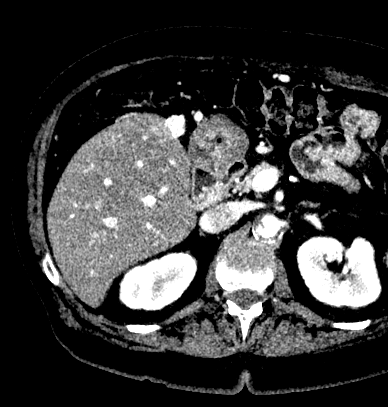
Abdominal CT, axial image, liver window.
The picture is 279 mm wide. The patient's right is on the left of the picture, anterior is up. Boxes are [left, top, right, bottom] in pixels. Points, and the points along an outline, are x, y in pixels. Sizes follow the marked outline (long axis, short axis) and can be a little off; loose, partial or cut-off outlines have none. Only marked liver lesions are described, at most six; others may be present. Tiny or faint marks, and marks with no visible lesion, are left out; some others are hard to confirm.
{"findings": "This slice shows a hyperattenuating lesion in the liver.", "position": "It lies at (180, 122).", "impression": "Hyperattenuating lesion in the liver on this slice."}